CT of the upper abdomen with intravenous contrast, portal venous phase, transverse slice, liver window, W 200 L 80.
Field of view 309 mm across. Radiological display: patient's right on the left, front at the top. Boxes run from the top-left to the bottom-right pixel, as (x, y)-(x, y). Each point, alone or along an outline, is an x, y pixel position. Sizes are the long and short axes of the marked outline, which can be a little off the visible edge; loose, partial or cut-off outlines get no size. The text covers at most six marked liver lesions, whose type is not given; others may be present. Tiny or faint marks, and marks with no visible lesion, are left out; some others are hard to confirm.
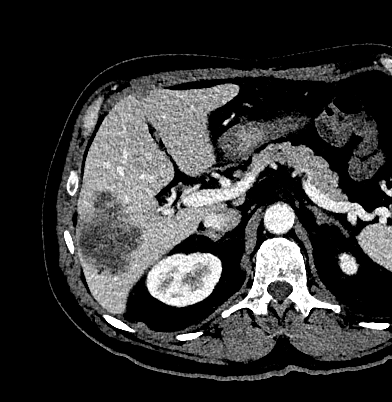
Hypoattenuating, poorly enhancing lesion in the right hepatic lobe, about 67 x 52 mm. Its attenuation is about 50 HU; the adjacent liver is about 115 HU. Position: (77, 191)-(141, 274).